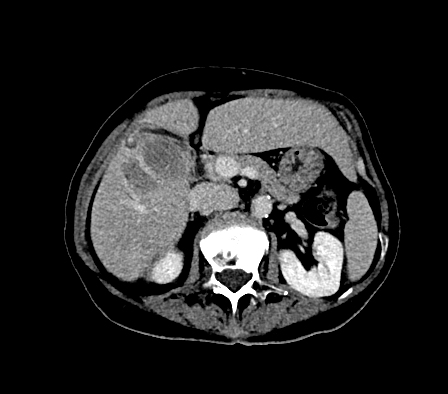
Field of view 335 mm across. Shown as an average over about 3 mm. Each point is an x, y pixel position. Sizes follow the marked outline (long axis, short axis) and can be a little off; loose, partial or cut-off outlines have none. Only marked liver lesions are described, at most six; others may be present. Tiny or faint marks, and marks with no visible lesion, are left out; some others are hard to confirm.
Abdominal CT with intravenous contrast, portal venous phase, axial image, liver window.
Hypoattenuating lesion mostly in the right hepatic lobe. It is larger on the slices above. Its attenuation is about 70 HU; the adjacent liver is about 90 HU. Location on the image: (163, 160).